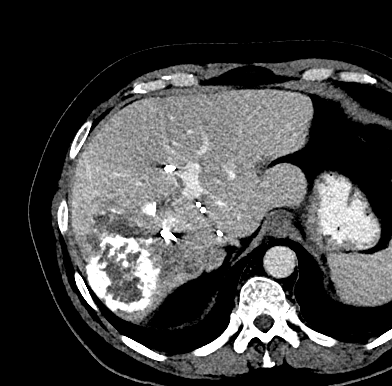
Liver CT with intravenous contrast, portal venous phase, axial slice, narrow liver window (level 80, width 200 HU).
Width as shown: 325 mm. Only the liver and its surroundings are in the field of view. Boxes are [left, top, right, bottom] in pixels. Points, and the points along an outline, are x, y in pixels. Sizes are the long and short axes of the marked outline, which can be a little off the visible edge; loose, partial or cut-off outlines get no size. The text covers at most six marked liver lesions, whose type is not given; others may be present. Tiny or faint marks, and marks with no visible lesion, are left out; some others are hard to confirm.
Large heterogeneous lesion in the right liver lobe. Location on the image: (125, 261).